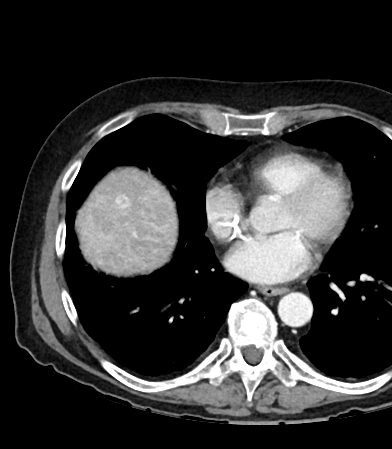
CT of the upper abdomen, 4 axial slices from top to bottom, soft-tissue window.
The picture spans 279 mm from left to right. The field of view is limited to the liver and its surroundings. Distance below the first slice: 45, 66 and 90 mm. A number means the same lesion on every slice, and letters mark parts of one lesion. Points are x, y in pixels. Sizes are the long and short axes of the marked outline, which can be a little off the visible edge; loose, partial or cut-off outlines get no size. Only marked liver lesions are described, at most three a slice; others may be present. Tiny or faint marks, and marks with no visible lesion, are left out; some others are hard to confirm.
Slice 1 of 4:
(1) There is a hyperattenuating focal lesion in the right hepatic lobe. It lies at (122, 201).
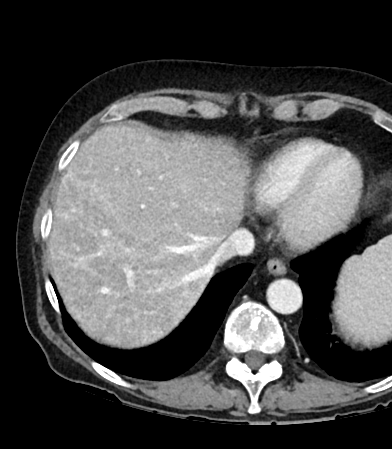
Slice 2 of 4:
(2) Faintly hypoattenuating focal lesion in the right hepatic lobe. It is hypoattenuating to the liver parenchyma by about 15 HU (105 versus 120 HU). It lies at (86, 242).
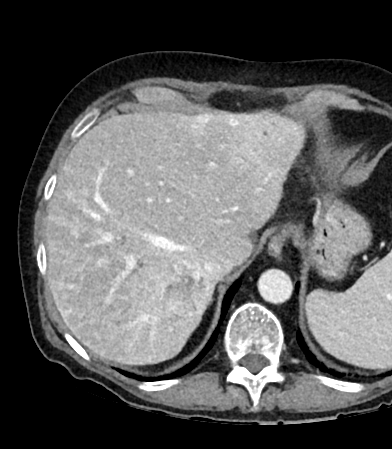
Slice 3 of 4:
This slice shows two marked liver lesions. (3) Hypoattenuating mass lesion mainly in the right lobe, at (186, 290). (4) Slightly hypoattenuating focal lesion, in the right lobe, at (91, 282). Lesion 3 measures about 120 HU against about 150 HU in the liver around it. It is heterogeneous, ranging from about 80 to 150 HU.
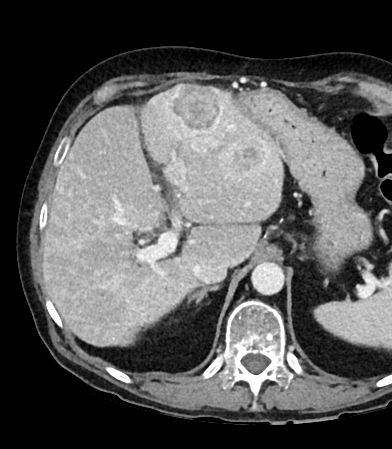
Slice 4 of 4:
Two focal liver lesions are marked on this slice. (5) Rounded hypoattenuating lesion, 36 by 32 mm, in the left hepatic lobe, at (198, 106). (6) Lesion, 21 by 15 mm, in the left lobe, at (248, 157). Lesion 5 measures about 120 HU against about 150 HU in the liver around it. Its attenuation is heterogeneous, from about 90 to 145 HU.
Impression: These slices show six marked liver lesions in both lobes. The largest by volume has a longest axial diameter of 36 mm over all slices, spans 36 mm from top to bottom and holds about 17 mL.